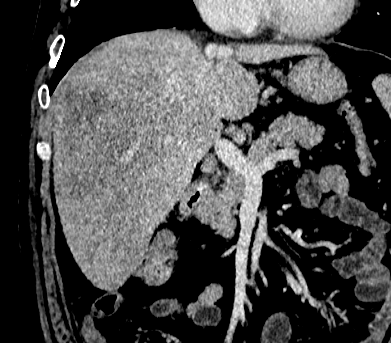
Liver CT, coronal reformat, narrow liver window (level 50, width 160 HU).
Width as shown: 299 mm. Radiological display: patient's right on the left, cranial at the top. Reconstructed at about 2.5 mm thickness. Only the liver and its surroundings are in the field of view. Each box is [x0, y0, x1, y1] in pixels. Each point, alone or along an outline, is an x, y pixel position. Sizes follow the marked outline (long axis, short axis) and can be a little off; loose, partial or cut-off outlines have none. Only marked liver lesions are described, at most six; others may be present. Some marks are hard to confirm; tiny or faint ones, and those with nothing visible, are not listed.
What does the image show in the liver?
There is a large heterogeneous lesion in the right lobe.
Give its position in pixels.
Location on the image: (97, 124).